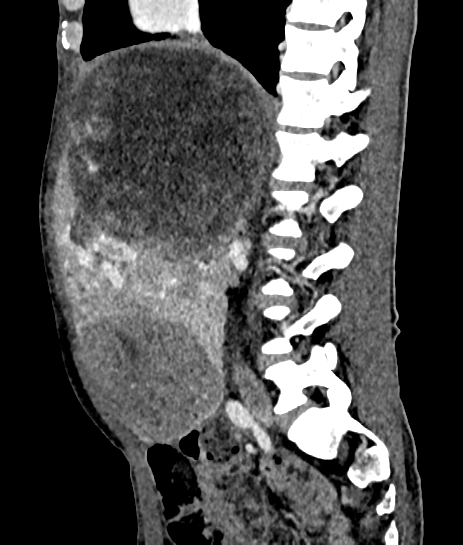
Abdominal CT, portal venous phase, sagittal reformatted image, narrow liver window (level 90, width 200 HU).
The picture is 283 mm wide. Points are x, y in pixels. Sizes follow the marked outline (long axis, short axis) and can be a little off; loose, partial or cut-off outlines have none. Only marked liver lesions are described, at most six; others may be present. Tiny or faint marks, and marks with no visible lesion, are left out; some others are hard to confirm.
Findings: Three marked liver lesions are seen on this plane. (1) Large hypoattenuating lesion in the liver, abutting the liver capsule, at (169, 141). (2) 9.4 x 7.2 cm hypoattenuating mass lesion in the liver, at (155, 373). (3) Hypoattenuating lesion, in the liver, at (186, 290). Lesion 1's attenuation is about 40 HU; the adjacent liver is about 105 HU. It enhances only in part, measuring from about 20 to 70 HU.
IMPRESSION: Multiple liver lesions. All are hypoattenuating to the liver.